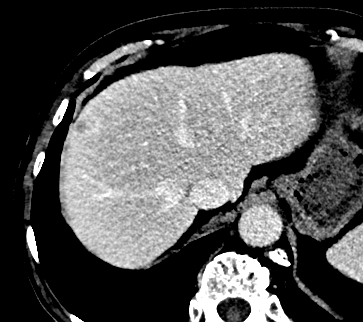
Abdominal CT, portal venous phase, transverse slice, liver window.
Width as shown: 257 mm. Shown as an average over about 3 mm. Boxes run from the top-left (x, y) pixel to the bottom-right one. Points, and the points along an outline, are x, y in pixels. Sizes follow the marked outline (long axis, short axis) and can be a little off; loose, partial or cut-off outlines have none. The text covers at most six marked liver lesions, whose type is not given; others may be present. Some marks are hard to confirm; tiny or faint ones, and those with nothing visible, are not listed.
Findings: A hypoattenuating lesion is seen in the right lobe; it measures about 8 mm on this slice. It is too small to characterize. Outline: 81,121 85,123 86,127 82,131 79,131 76,129 76,125.
IMPRESSION: Hypoattenuating lesion, 8 mm, in the right lobe.